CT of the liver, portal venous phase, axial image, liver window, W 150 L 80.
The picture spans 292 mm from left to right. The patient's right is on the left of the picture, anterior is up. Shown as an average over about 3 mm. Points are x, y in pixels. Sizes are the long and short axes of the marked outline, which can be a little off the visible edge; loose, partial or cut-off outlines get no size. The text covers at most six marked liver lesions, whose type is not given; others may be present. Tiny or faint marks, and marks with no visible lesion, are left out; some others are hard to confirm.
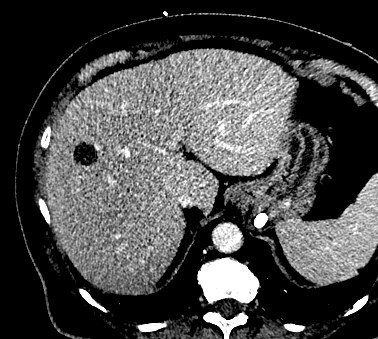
- Findings: A rounded hypoattenuating lesion is seen in the right liver lobe; it measures about 19 x 17 mm on this slice.
- Appearance: Its attenuation is about 0 HU; the adjacent liver is about 85 HU. It is well circumscribed.
- Impression: Rounded hypoattenuating lesion in the right liver lobe, 1.9 cm on this slice.